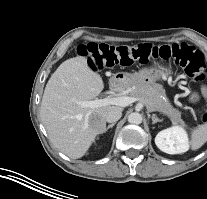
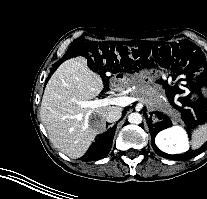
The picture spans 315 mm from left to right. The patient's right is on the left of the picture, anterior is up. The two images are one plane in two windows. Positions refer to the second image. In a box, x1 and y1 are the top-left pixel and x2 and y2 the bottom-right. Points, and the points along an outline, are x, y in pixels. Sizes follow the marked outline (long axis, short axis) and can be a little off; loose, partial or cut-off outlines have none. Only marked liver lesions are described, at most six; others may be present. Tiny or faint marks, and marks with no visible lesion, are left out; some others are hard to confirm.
CT abdomen, portal venous phase, axial image, shown in an abdominal window and a narrow liver window.
- Findings: Hypoattenuating mass in the right liver lobe, about 3.1 x 2.5 cm.
- Appearance: It is hypoattenuating to the liver parenchyma by about 35 HU (75 versus 110 HU).
- Position: Its outline runs through 92,113 98,113 100,115 101,115 103,119 103,121 104,122 103,124 103,129 102,130 100,131 95,131 94,130 92,130 89,127 89,124 88,123 88,118.
- Impression: Hypoattenuating mass in the right liver lobe, 3.1 cm on this slice.